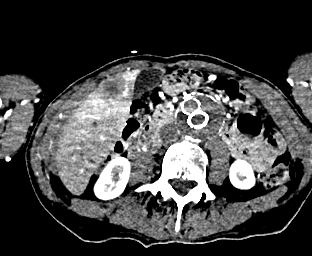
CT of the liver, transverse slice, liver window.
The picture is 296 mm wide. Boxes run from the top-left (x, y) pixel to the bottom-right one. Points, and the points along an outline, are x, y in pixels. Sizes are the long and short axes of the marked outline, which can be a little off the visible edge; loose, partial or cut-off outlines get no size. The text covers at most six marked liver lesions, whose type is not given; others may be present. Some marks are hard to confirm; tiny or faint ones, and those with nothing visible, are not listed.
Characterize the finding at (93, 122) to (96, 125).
Hypoattenuating lesion in the right liver lobe, about 4 mm. It is too small to characterize.
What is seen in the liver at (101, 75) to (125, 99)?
Hypoattenuating focal lesion mainly in the right lobe, about 26 x 22 mm. It is hypoattenuating to the liver parenchyma by about 25 HU (60 versus 85 HU).